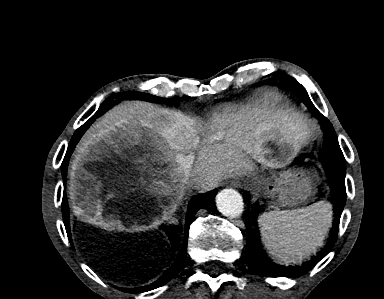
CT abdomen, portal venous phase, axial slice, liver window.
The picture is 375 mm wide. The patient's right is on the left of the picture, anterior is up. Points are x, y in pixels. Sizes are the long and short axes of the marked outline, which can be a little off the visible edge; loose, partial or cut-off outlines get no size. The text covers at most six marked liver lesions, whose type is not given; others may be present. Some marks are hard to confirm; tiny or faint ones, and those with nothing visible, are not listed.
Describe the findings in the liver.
This slice shows two marked liver lesions. (1) 128 x 103 mm hypoattenuating mass mostly in the right hepatic lobe, at (130, 178). (2) Hypoattenuating mass, 36 x 28 mm, in the left liver lobe, at (276, 148).
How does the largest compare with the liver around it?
Lesion 1's attenuation is about 50 HU; the adjacent liver is about 95 HU. It is partially enhancing, ranging from about 15 to 85 HU.